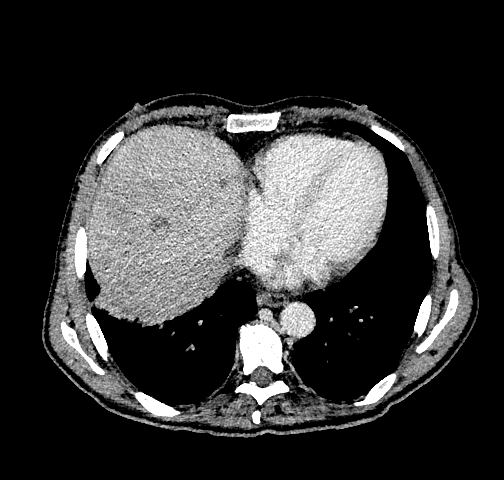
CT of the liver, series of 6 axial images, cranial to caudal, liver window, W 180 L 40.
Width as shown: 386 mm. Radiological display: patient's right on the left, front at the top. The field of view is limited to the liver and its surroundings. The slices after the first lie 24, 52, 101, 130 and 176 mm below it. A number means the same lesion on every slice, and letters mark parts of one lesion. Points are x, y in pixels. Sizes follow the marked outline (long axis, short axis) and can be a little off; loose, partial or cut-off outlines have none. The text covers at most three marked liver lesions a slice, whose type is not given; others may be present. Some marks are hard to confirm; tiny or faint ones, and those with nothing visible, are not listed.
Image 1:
At least two marked liver lesions are seen on this slice. (1) Hypoattenuating lesion, 15 x 13 mm, in the right liver lobe, at (158, 223). (2) 8 mm hypoattenuating focal lesion in the left hepatic lobe, at (224, 182). Lesion 2 is too small to characterize. Lesion 1 is hypoattenuating to the liver parenchyma by about 30 HU (40 versus 70 HU).
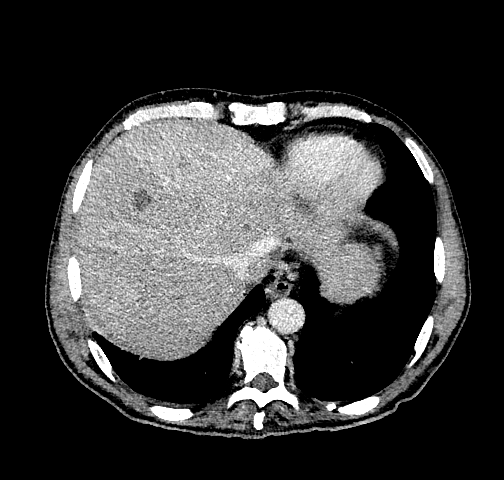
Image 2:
At least two marked liver lesions are seen on this slice. (3) Lesion mainly in the left lobe, at (235, 232). This slice passes near its upper end. (4) 18 x 16 mm hypoattenuating focal lesion in the right hepatic lobe, at (141, 200).
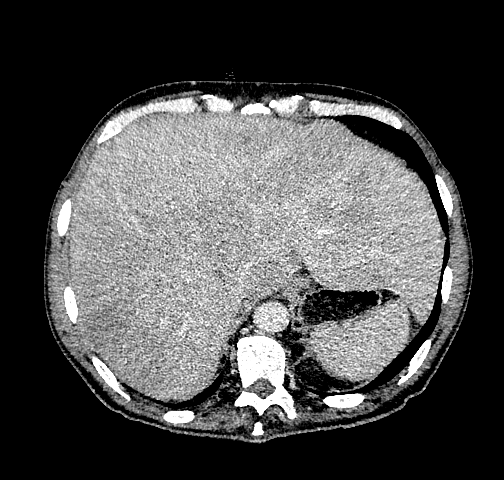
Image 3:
This slice shows at least three marked liver lesions. (5) Faintly hypoattenuating lesion in the right hepatic lobe, toward the back, at (106, 327). (6) Faintly hypoattenuating mass lesion in the left hepatic lobe, at (359, 212). (7) Hypoattenuating lesion, in the liver, at (219, 274). Lesion 5 measures about 50 HU against about 60 HU in the liver around it.
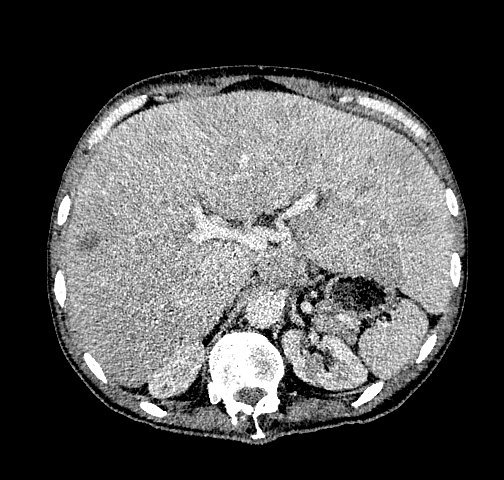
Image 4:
At least three marked liver lesions are seen on this slice. (8) Slightly hypoattenuating lesion in the left liver lobe, at (279, 115). (9) Mildly hypoattenuating lesion in the left liver lobe, at (306, 155). (10) Oval hypoattenuating focal lesion, 20 x 14 mm, in the right lobe, at (89, 240). Lesion 8 is hypoattenuating to the liver parenchyma by about 10 HU (70 versus 80 HU).
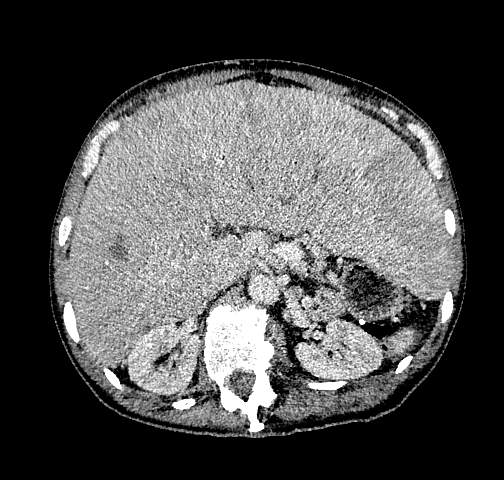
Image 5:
This slice shows at least four marked liver lesions. (11) Slightly hypoattenuating mass lesion, in the left lobe, at (375, 171). (8) Lobulated slightly hypoattenuating lesion, in the left hepatic lobe, at (254, 114). (12) Slightly hypoattenuating lesion, in the left hepatic lobe, at (300, 121). Lesion 11 is hypoattenuating to the liver parenchyma by about 10 HU (60 versus 70 HU). Its outline is notched, as when neighboring lesions touch.
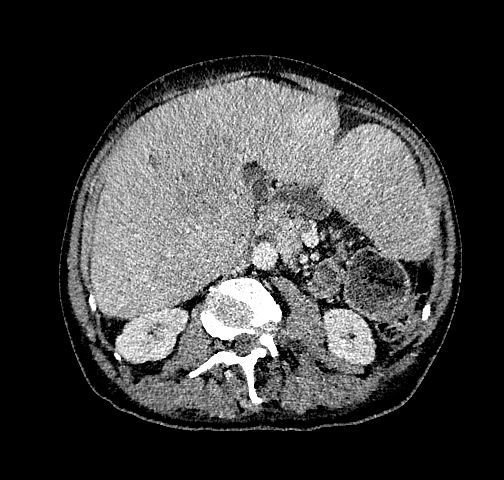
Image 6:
(13) Hypoattenuating lesion in the liver. Location on the image: (155, 165).
Conclusion: The scan holds more than 15 marked liver lesions in both lobes.